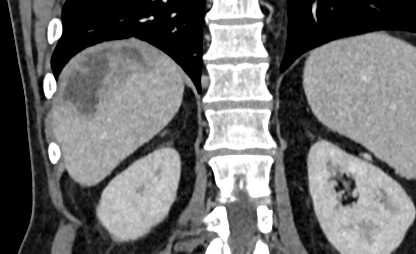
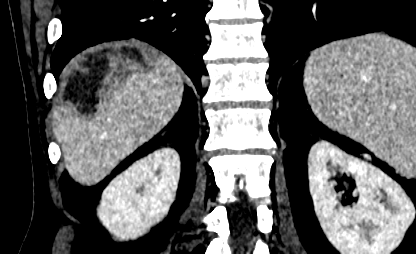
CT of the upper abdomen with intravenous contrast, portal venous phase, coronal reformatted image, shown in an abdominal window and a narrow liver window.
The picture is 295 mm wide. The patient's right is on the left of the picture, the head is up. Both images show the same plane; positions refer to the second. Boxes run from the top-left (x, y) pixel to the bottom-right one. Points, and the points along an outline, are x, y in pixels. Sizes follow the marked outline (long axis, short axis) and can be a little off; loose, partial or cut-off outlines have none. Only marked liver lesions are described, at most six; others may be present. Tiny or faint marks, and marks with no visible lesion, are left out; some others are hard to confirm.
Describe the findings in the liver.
There is a lobulated hypoattenuating mass in the right liver lobe, subcapsular, measuring about 67 x 38 mm overall.
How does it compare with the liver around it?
It measures about 35 HU against about 105 HU in the liver around it. It enhances only in part, measuring from about 15 to 85 HU. Its outline is notched, as when neighboring lesions touch.
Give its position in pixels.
Its edge follows 120,42 126,42 140,48 149,63 149,67 136,67 124,78 109,79 99,95 95,113 88,117 80,115 62,98 66,76 85,52 104,47 105,45 119,44.